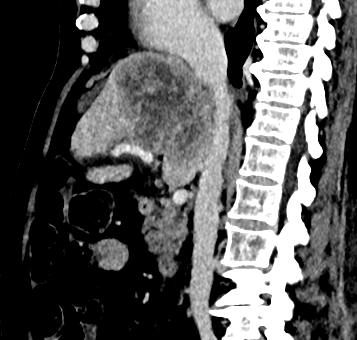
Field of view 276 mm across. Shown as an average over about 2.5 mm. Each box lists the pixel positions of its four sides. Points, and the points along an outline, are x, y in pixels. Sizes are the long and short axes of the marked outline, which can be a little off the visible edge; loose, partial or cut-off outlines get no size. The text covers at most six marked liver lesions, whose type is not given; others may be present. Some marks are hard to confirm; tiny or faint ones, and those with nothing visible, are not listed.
CT abdomen, sagittal reformat, liver window, W 180 L 70.
{"findings": "Ovoid hypoattenuating lesion mainly in the left lobe, about 92 x 70 mm.", "appearance": "It measures about 50 HU against about 95 HU in the liver around it.", "position": "left=115, top=54, right=211, bottom=164.", "impression": "Ovoid hypoattenuating lesion mainly in the left lobe, 9.2 cm on this plane."}